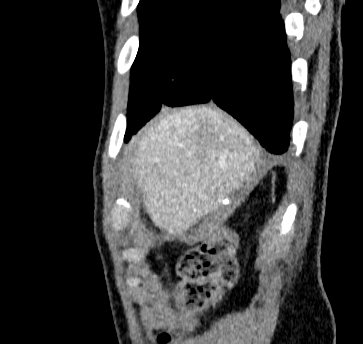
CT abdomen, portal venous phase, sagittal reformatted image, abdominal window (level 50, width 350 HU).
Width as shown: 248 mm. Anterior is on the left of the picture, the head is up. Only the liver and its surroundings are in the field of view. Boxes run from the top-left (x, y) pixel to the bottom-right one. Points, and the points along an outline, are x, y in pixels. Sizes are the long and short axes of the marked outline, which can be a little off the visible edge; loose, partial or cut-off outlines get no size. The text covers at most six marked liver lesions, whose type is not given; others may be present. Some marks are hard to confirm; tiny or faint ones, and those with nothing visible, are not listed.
FINDINGS: Hypoattenuating lesion in the right hepatic lobe. It measures about 95 HU against about 115 HU in the liver around it. Location on the image: (212, 138).
Conclusion: Hypoattenuating lesion in the right hepatic lobe.